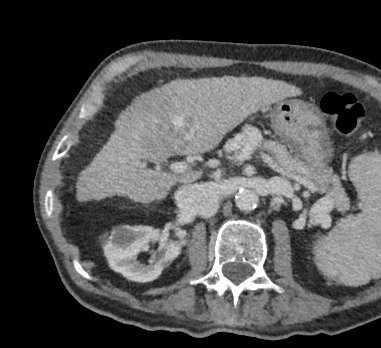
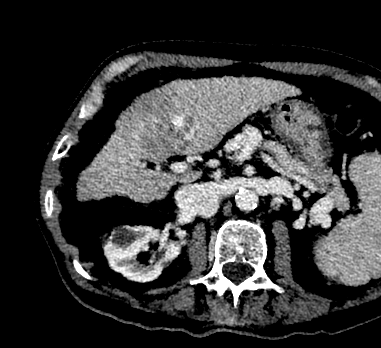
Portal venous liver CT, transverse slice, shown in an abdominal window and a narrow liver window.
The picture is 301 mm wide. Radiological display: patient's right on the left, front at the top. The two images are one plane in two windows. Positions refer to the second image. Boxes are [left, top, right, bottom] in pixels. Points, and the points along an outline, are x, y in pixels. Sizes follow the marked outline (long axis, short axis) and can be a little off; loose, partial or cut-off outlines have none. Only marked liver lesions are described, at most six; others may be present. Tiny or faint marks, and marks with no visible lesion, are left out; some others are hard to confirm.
FINDINGS: A rounded hypoattenuating lesion is seen in the liver; it measures about 37 by 32 mm on this slice. It is hypoattenuating to the liver parenchyma by about 20 HU (80 versus 100 HU). It lies within [140, 121, 186, 160].
Impression: Rounded hypoattenuating lesion in the liver, up to 3.7 cm here.